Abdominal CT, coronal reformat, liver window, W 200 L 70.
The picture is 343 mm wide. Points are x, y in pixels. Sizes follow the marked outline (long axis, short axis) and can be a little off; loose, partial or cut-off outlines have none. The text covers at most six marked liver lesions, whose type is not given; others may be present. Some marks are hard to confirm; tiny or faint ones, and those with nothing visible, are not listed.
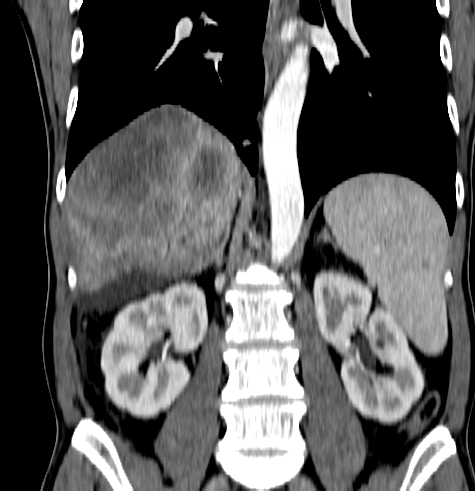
Large hypoattenuating mass in the right lobe, subcapsular. It measures about 50 HU against about 75 HU in the liver around it. It lies at (127, 189).